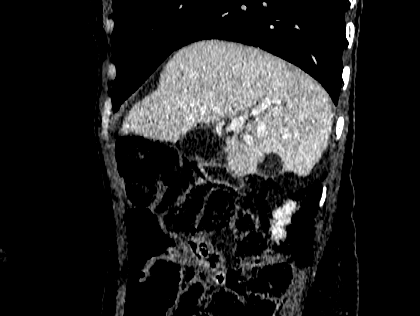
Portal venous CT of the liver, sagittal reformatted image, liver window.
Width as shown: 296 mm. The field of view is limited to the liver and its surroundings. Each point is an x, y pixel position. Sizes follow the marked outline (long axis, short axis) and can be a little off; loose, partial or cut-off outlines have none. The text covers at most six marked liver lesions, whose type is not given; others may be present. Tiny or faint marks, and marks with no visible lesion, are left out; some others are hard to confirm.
Findings: A round hypoattenuating lesion is seen in the right hepatic lobe, toward the back; it measures about 1.9 x 1.6 cm on this plane. Its attenuation is about 25 HU; the adjacent liver is about 115 HU. It is well circumscribed.
Summary: Round hypoattenuating lesion, 1.9 cm, in the right hepatic lobe.